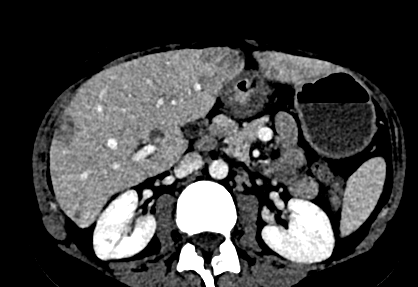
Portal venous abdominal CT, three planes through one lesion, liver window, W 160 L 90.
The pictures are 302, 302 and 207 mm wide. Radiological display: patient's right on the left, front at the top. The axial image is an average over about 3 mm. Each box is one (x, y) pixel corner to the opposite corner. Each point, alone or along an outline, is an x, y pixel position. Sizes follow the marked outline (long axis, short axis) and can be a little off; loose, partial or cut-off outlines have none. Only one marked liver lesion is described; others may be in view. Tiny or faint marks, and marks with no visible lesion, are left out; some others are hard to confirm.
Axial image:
There is a hypoattenuating lesion in the right hepatic lobe, measuring about 2.0 x 1.5 cm. Its attenuation is about 75 HU; the adjacent liver is about 100 HU. Location on the image: (54, 117) to (74, 143).
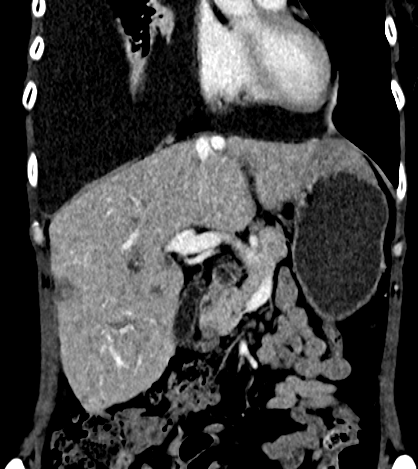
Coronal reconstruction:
1.8 x 1.6 cm. Location on the image: (54, 278) to (75, 301).
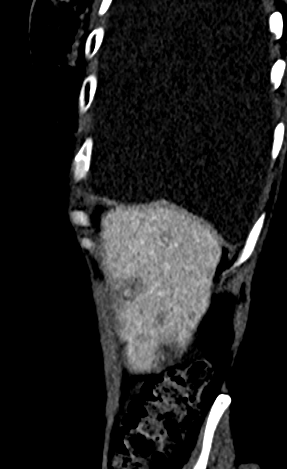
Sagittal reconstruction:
2.2 x 1.5 cm. Its bounding box is (117, 277) to (143, 301).
Summary: The lesion spans 17 mm transverse, 20 mm anteroposterior and 18 mm craniocaudal, volume about 2.7 mL.